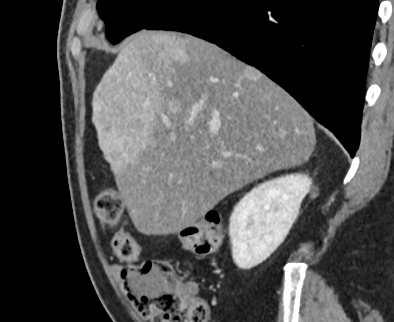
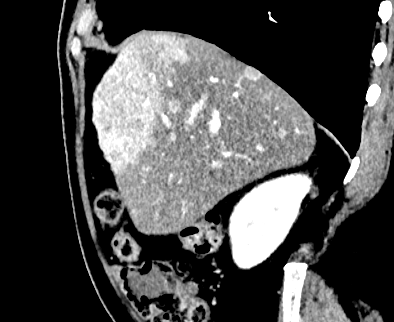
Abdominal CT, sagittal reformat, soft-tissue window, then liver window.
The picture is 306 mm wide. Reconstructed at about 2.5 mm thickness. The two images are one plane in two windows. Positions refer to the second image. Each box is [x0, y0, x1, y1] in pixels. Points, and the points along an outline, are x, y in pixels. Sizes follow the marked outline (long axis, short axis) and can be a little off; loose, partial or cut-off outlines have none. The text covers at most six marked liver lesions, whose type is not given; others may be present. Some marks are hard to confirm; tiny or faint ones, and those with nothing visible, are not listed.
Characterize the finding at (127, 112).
Lesion in the liver.
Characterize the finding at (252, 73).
Hyperattenuating lesion in the right lobe, toward the back, about 11 x 8 mm. It is hyperattenuating to the liver parenchyma by about 35 HU (90 versus 55 HU).